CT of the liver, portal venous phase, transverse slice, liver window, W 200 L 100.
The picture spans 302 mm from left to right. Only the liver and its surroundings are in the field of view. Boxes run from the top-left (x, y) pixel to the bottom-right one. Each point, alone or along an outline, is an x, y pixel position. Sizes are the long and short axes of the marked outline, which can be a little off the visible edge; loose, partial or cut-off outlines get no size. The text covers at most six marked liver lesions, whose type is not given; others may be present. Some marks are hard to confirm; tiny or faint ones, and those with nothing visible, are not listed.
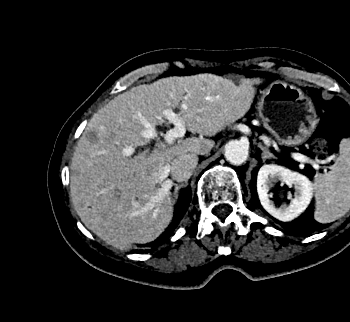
Description: At least two marked liver lesions are seen on this slice. (1) Round hypoattenuating lesion, 1.2 x 1.0 cm, in the right lobe, within (85, 130) to (98, 142). (2) Hypoattenuating lesion in the left hepatic lobe, at (236, 80). Lesion 1's attenuation is about 85 HU; the adjacent liver is about 115 HU.
Summary: Multiple liver lesions in both lobes.